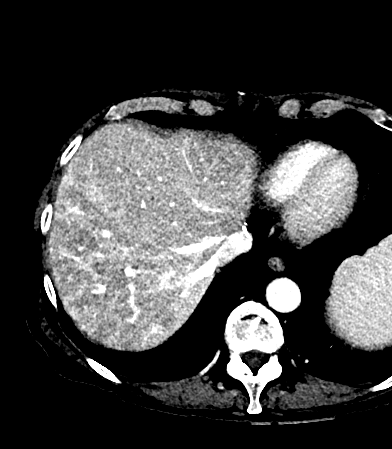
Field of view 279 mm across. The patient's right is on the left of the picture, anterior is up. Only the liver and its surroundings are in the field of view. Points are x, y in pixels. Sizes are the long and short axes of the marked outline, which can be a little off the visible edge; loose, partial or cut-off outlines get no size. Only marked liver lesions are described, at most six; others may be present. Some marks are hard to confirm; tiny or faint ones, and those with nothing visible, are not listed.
Liver CT, axial image, liver window, W 150 L 100.
FINDINGS: A slightly hypoattenuating lesion is seen in the right lobe. It is hypoattenuating to the liver parenchyma by about 15 HU (110 versus 125 HU). Position: (79, 238).
Summary: Slightly hypoattenuating lesion in the right lobe.